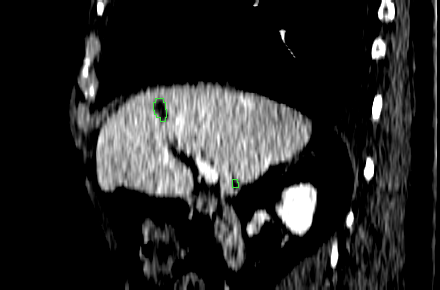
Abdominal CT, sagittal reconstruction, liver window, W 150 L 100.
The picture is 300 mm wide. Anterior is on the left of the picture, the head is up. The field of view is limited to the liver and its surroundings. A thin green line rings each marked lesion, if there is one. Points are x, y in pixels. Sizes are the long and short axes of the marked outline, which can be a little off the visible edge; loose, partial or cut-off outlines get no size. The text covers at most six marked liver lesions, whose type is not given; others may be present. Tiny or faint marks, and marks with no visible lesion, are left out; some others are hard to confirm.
Two focal liver lesions are marked on this plane. (1) Hypoattenuating lesion, 16 x 8 mm, in the liver, at (159, 107). (2) 5 mm hypoattenuating lesion in the liver, at (235, 184). Lesion 2 is too small to characterize. Lesion 1's attenuation is about 30 HU; the adjacent liver is about 125 HU. Its margin is well defined.